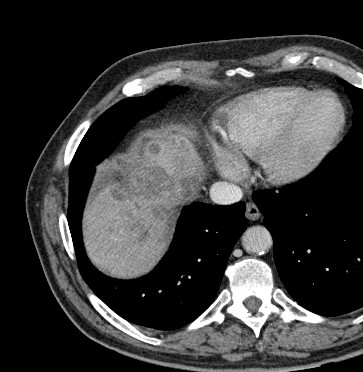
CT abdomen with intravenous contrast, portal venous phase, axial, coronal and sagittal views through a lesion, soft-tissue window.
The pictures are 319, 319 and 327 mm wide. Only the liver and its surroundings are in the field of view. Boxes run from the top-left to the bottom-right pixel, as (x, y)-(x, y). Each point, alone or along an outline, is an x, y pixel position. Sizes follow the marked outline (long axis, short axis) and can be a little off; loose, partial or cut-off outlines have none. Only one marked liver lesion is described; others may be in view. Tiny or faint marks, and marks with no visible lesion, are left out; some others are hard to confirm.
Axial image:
This slice shows a round hypoattenuating lesion in the right hepatic lobe, about 14 by 12 mm. It is hypoattenuating to the liver parenchyma by about 35 HU (40 versus 75 HU). Position: (153, 205)-(168, 218).
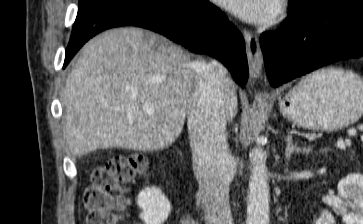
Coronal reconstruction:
It lies at (160, 44).
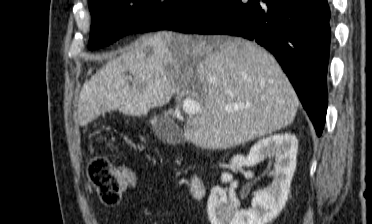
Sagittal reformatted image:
Position: (211, 44).
Summary: Round hypoattenuating lesion in the right hepatic lobe.